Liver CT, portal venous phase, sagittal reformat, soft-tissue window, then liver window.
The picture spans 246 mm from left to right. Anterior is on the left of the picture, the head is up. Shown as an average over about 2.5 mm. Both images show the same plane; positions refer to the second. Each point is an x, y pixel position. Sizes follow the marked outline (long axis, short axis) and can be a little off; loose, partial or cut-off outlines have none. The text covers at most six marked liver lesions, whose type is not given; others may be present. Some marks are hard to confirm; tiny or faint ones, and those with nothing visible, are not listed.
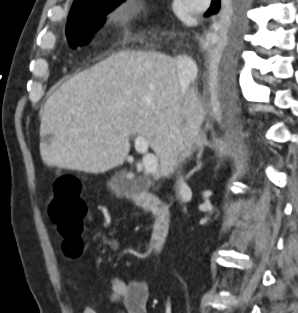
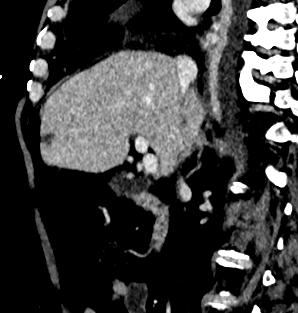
Findings: There is a hypoattenuating lesion in the left liver lobe, measuring about 12 x 9 mm. It measures about 35 HU against about 100 HU in the liver around it. Its margin is well defined. Position: (47, 138).
Impression: Hypoattenuating lesion in the left liver lobe, up to 1.2 cm here.